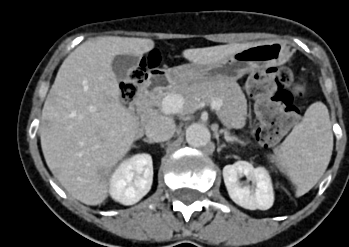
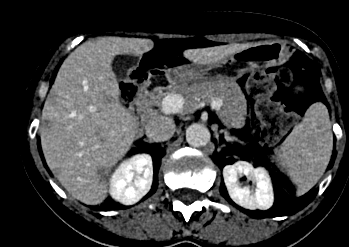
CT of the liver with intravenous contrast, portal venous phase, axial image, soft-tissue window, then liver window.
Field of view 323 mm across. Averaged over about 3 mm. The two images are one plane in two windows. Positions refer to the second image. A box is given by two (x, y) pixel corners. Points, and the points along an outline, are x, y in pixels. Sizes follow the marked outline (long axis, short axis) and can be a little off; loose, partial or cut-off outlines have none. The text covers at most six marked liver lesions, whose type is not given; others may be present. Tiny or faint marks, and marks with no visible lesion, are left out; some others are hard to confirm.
On this image: This slice shows at least two marked liver lesions. (1) Hypoattenuating lesion, 8 mm, in the right hepatic lobe, within (43, 120)-(51, 127). (2) Hypoattenuating focal lesion, in the right hepatic lobe, toward the back, at (101, 172). Lesion 1 is too small to characterize.
IMPRESSION: Multiple liver lesions in the right lobe.